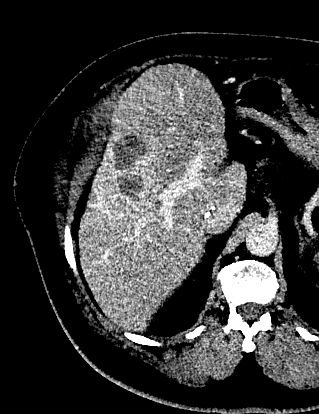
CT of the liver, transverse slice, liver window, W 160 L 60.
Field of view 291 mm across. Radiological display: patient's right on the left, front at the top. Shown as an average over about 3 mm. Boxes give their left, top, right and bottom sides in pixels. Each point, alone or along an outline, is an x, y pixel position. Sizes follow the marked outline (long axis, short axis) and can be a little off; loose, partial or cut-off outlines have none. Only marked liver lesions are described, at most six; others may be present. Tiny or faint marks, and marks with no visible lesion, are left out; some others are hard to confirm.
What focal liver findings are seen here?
This slice shows two marked areas that join into one lesion outside it. (1a) Hypoattenuating part, 33 by 25 mm, in the right liver lobe, within left=113, top=136, right=144, bottom=168. (1b) 23 by 19 mm rounded hypoattenuating part in the right liver lobe, within left=119, top=176, right=142, bottom=195.
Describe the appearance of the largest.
Part 1a's attenuation is about 35 HU; the adjacent liver is about 80 HU.